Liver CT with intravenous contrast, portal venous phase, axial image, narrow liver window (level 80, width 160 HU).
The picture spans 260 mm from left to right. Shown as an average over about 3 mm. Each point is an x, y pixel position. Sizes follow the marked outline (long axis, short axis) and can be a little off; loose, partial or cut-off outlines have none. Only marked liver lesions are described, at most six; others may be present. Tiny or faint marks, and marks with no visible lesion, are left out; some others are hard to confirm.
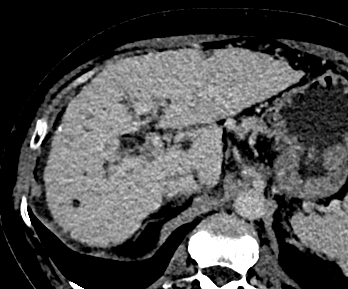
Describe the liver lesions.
Three marked liver lesions are seen on this slice. (1) Hypoattenuating focal lesion in the liver, at (185, 144). It is larger on the slices above. (2) 7 mm hypoattenuating lesion in the right liver lobe, posteriorly, at (76, 203). (3) Hypoattenuating lesion in the left lobe, subcapsular, at (206, 52). It is larger on the slices below. At this size, lesion 2 is too small to characterize.